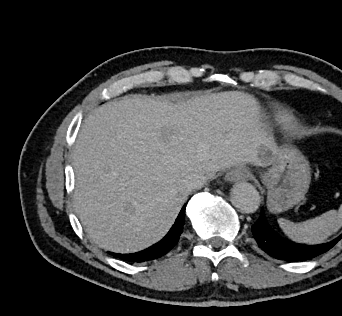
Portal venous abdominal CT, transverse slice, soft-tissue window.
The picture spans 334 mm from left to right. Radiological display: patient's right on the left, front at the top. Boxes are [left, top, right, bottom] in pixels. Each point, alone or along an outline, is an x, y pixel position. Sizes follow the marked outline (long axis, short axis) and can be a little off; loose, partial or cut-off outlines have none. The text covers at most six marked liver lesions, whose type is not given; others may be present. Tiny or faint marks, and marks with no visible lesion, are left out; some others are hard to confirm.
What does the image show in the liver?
This slice shows at least three marked liver lesions. (1) Poorly enhancing, hypoattenuating focal lesion, 19 x 16 mm, in the left hepatic lobe, within [257, 145, 272, 163]. (2) 19 x 16 mm hypoattenuating focal lesion in the liver, within [160, 126, 177, 142]. (3) 12 x 10 mm hypoattenuating focal lesion in the right lobe, within [124, 203, 134, 213].
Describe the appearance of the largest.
Lesion 1 is hypoattenuating to the liver parenchyma by about 35 HU (50 versus 85 HU).